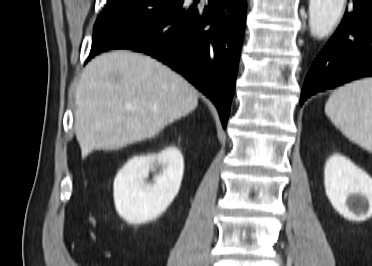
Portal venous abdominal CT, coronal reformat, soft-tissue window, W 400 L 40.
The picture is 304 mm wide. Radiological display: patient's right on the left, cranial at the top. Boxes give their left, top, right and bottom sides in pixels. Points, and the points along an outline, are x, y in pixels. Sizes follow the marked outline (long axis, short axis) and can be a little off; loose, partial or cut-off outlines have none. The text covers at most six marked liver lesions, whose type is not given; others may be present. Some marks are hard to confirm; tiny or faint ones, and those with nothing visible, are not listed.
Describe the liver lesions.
Rounded hypoattenuating lesion in the right liver lobe, about 12 x 10 mm.
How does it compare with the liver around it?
Its attenuation is about 75 HU; the adjacent liver is about 115 HU.
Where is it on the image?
Its edge follows (109, 73) (121, 73) (120, 82) (111, 82) (111, 80) (109, 79).